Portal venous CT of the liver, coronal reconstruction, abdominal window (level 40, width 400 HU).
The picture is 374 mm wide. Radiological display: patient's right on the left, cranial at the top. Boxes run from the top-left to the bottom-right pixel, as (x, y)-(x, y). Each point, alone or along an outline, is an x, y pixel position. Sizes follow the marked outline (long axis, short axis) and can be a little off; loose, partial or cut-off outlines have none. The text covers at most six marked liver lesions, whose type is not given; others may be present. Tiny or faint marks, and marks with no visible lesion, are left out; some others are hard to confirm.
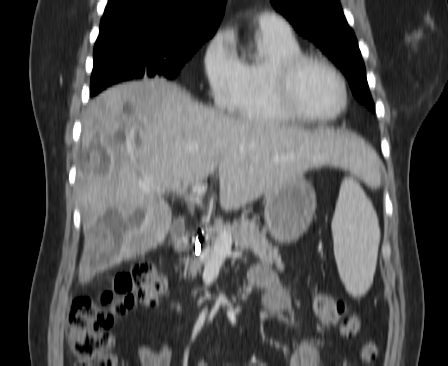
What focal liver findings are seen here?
There are at least four marked areas on this plane; they are parts of at least two liver lesions. (1) Large lobulated hypoattenuating mass lesion, in the right lobe, subcapsular, at (107, 235). (2a) Lobulated hypoattenuating part, in the right hepatic lobe, at (96, 157). (2b) 13 by 10 mm hypoattenuating part in the right hepatic lobe, within (122, 102)-(133, 116). (2c) Hypoattenuating part, 14 by 9 mm, in the liver, within (132, 132)-(143, 149).
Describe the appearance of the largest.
Lesion 1 measures about 35 HU against about 75 HU in the liver around it. It is partially enhancing, ranging from about 10 to 70 HU. It could be a cluster of lesions or two adjacent lesions that have merged.